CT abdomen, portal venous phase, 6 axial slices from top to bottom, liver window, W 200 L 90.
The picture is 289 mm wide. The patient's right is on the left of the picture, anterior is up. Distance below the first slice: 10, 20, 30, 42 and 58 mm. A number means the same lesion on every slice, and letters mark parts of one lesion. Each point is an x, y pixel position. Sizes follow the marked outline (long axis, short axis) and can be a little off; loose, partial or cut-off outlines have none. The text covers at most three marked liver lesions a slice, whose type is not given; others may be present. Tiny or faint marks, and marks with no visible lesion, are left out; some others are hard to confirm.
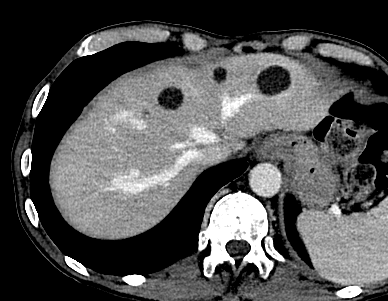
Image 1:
Three focal liver lesions are marked on this slice. (1) Hypoattenuating focal lesion, 2.5 x 2.0 cm, in the left hepatic lobe, at (273, 80). (2) 1.8 x 1.7 cm round hypoattenuating focal lesion in the liver, at (171, 98). (3) 1.1 x 0.9 cm hypoattenuating lesion in the left lobe, at (219, 74). Lesion 1's attenuation is about 10 HU; the adjacent liver is about 115 HU. It is well circumscribed.
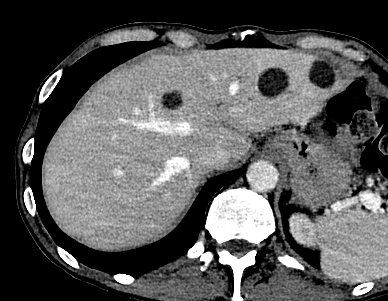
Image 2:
This slice shows three marked liver lesions. (1) Rounded hypoattenuating focal lesion, 2.3 x 2.0 cm, in the left liver lobe, at (273, 82). (4) 2.3 x 1.9 cm hypoattenuating lesion in the left lobe, at (319, 74). (2) 1.5 x 1.3 cm round hypoattenuating lesion in the liver, at (172, 100). Lesion 1's attenuation is about 10 HU; the adjacent liver is about 115 HU. Its margin is well defined.
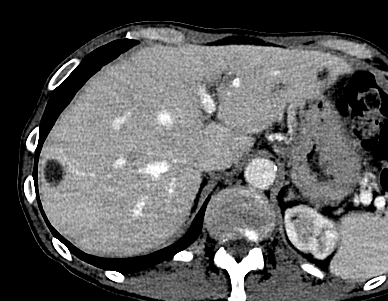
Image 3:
Two marked liver lesions are seen on this slice. (5) 1.8 x 1.4 cm oval hypoattenuating lesion in the right liver lobe, at (53, 171). (4) Rounded hypoattenuating lesion in the left lobe, at (324, 73). This slice passes near its lower end. Lesion 5 is hypoattenuating to the liver parenchyma by about 95 HU (20 versus 115 HU). It is well defined.
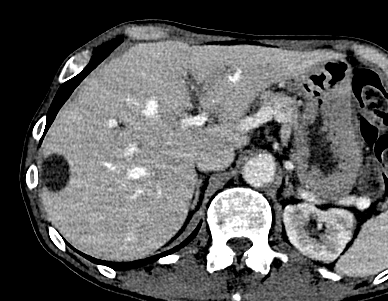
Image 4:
(5) There is a hypoattenuating focal lesion in the right hepatic lobe, measuring about 2.7 x 2.2 cm. It is hypoattenuating to the liver parenchyma by about 95 HU (15 versus 110 HU). Its margin is well defined.
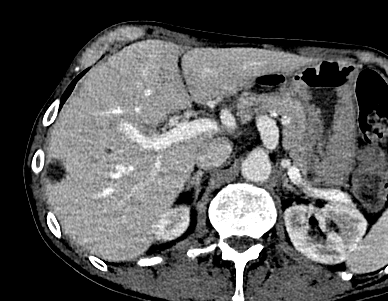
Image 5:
Two marked liver lesions are seen on this slice. (5) 1.8 x 1.6 cm hypoattenuating lesion in the right hepatic lobe, at (54, 172). (6) 0.4 cm hypoattenuating lesion in the right lobe, at (109, 151). At this size, lesion 6 is too small to characterize. Lesion 5 is hypoattenuating to the liver parenchyma by about 100 HU (15 versus 115 HU). Its margin is well defined.
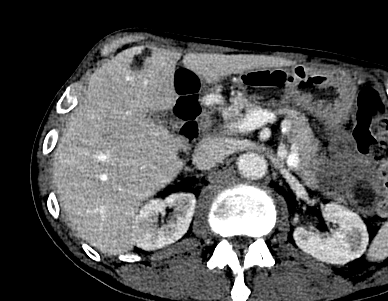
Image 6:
This slice shows two marked liver lesions. (7) Hypoattenuating lesion, 1.9 x 0.9 cm, in the liver, at (138, 62). (8) Hypoattenuating lesion, 0.6 cm, in the right lobe, at (180, 154). Lesion 8 is too small to characterize. Lesion 7 measures about 20 HU against about 115 HU in the liver around it. Its margin is well defined.
Impression: These slices show eight marked liver lesions in both lobes. The largest spans 22 mm transverse, 28 mm anteroposterior and 30 mm craniocaudal, volume about 9.2 mL.